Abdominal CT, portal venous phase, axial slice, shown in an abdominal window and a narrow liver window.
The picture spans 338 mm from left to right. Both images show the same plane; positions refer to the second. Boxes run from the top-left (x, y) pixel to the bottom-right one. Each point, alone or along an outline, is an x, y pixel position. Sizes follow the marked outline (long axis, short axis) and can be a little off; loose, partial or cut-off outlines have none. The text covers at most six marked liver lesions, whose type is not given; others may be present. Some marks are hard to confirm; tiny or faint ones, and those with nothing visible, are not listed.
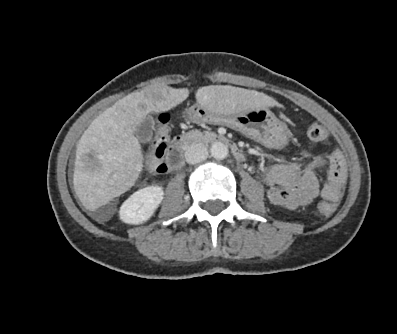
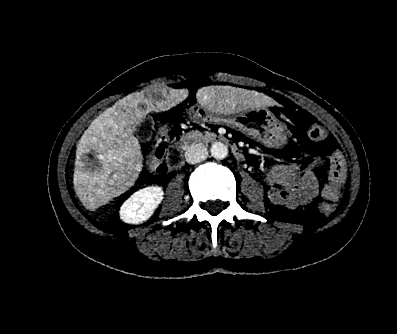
Three focal liver lesions are marked on this slice. (1) Ovoid hypoattenuating lesion, 2.1 x 1.6 cm, in the liver, outline 158,81 162,81 166,83 168,86 168,91 162,100 151,101 147,97 148,90 152,85. (2) Round hypoattenuating lesion in the right liver lobe, at (90, 162). It is larger on the slices above. (3) Hypoattenuating focal lesion, 0.7 x 0.5 cm, in the right hepatic lobe, toward the front, within (139, 103) to (146, 108). Lesion 3 is too small to characterize. Lesion 1 is hypoattenuating to the liver parenchyma by about 25 HU (75 versus 100 HU).